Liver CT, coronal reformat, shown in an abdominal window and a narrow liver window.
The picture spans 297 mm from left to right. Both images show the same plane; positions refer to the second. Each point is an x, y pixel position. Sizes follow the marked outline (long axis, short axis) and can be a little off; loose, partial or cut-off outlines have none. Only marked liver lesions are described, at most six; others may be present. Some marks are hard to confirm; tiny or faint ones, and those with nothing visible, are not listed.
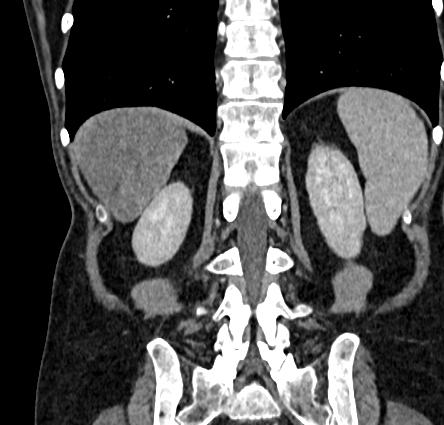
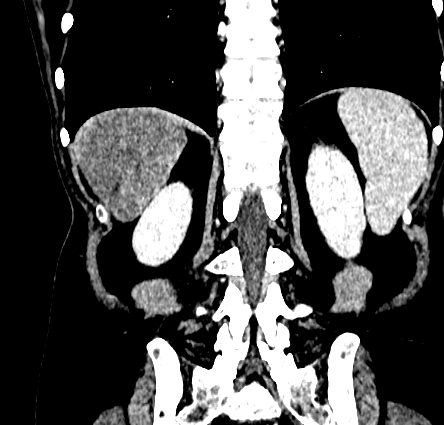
A large slightly hypoattenuating mass is seen in the right hepatic lobe. It is hypoattenuating to the liver parenchyma by about 15 HU (35 versus 50 HU). It could be a cluster of lesions or two adjacent lesions that have merged. Location on the image: (110, 155).